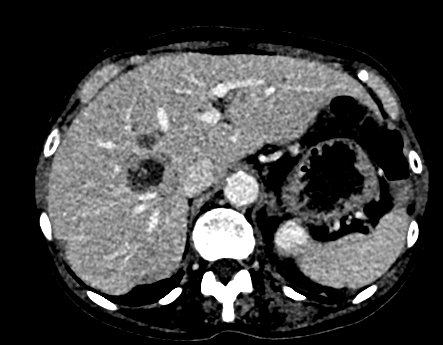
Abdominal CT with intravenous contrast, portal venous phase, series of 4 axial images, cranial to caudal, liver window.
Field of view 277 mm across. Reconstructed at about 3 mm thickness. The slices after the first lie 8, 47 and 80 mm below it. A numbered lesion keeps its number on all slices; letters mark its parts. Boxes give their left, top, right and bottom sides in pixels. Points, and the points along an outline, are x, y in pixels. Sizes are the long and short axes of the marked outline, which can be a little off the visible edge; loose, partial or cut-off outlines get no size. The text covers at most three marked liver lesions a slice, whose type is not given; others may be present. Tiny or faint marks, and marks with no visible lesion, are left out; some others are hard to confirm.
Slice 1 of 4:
This slice shows two marked areas that join into one lesion outside it. (1a) 2.9 x 2.1 cm ovoid hypoattenuating part mostly in the right hepatic lobe, within left=126, top=155, right=167, bottom=192. (1b) Poorly enhancing, hypoattenuating part, 1.3 x 1.0 cm, in the liver, within left=137, top=134, right=156, bottom=149. Part 1a measures about 40 HU against about 100 HU in the liver around it. It enhances only in part, measuring from about 20 to 75 HU.
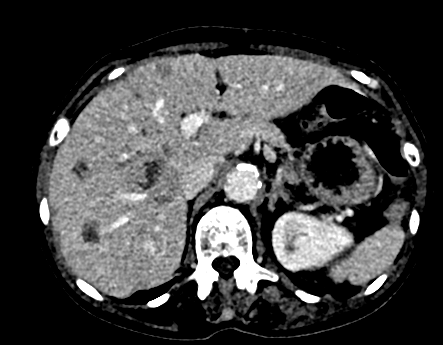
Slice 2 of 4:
This slice shows at least four marked liver lesions. (1) Hypoattenuating, poorly enhancing lesion mostly in the right hepatic lobe, at (150, 173). (2) 1.3 x 1.2 cm rounded poorly enhancing, hypoattenuating lesion in the right liver lobe, posteriorly, within left=82, top=223, right=98, bottom=242. (3) Round poorly enhancing, hypoattenuating focal lesion, 1.1 x 1.0 cm, in the right hepatic lobe, within left=72, top=161, right=88, bottom=177. Lesion 1 is hypoattenuating to the liver parenchyma by about 40 HU (55 versus 95 HU).
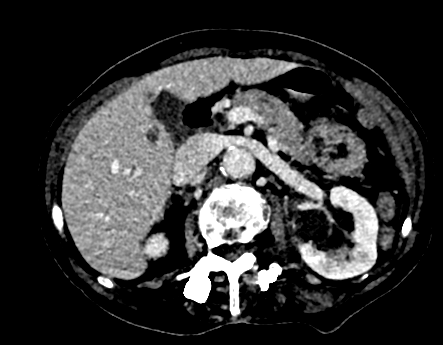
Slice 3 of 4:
Two marked liver lesions are seen on this slice. (4) 1.0 x 0.8 cm hypoattenuating, poorly enhancing focal lesion in the liver, within left=146, top=127, right=159, bottom=142. (5) Hypoattenuating lesion, 0.3 cm, in the liver, within left=148, top=93, right=151, bottom=96. At this size, lesion 5 is too small to characterize. Lesion 4's attenuation is about 55 HU; the adjacent liver is about 105 HU.
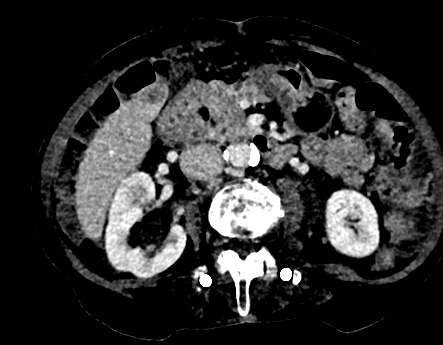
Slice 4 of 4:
(6) There is a hypoattenuating lesion in the liver, measuring about 1.4 x 0.8 cm. It measures about 70 HU against about 95 HU in the liver around it. Location on the image: left=142, top=88, right=162, bottom=101.
Summary: These slices show seven marked liver lesions.